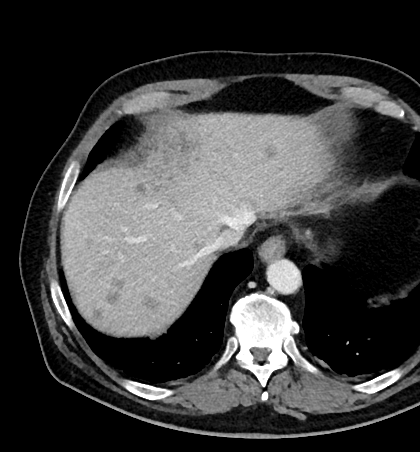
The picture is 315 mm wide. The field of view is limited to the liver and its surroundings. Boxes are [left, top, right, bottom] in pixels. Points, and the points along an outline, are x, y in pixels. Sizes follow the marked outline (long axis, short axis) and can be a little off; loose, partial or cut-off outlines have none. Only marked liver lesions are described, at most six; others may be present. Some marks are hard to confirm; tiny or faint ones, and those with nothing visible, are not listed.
Abdominal CT, portal venous phase, axial slice, soft-tissue window, W 350 L 50.
- Findings: There are seven marked areas on this slice; they are parts of six liver lesions. (1) Hypoattenuating mass, in the liver, at (174, 147). (2a) Hypoattenuating part, 11 by 9 mm, in the right hepatic lobe, toward the back, within [106, 290, 118, 303]. (3) Round hypoattenuating focal lesion, 10 by 9 mm, in the left liver lobe, within [264, 146, 276, 157]. (4) Hypoattenuating lesion, 10 by 8 mm, in the right hepatic lobe, toward the back, within [145, 298, 156, 308]. (5) 8 mm hypoattenuating focal lesion in the right lobe, posteriorly, within [92, 310, 101, 319]. (6) Hypoattenuating lesion, 8 mm, in the right hepatic lobe, within [136, 184, 145, 193]. Lesions 5 and 6 are too small to characterize.
- Appearance: Lesion 1's attenuation is about 75 HU; the adjacent liver is about 105 HU.
- Impression: Multiple liver lesions in both lobes. All are hypoattenuating to the liver.